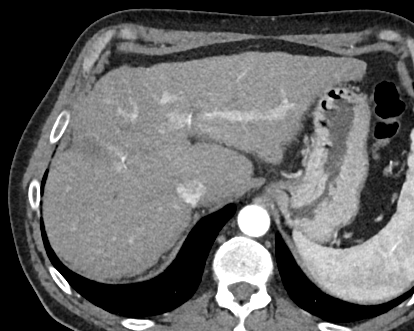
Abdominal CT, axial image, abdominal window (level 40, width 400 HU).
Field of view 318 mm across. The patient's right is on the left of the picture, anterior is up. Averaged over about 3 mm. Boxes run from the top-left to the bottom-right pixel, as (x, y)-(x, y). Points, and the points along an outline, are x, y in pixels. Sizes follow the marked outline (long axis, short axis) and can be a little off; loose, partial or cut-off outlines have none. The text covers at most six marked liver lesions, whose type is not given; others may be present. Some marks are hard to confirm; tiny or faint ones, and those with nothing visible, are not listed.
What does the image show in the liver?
Hypoattenuating focal lesion in the right hepatic lobe. This slice passes near its upper end.
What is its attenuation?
It measures about 35 HU against about 60 HU in the liver around it.
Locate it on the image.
Position: (90, 146).